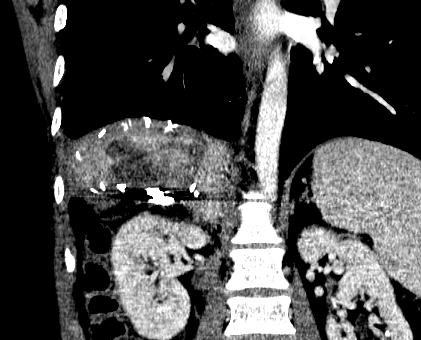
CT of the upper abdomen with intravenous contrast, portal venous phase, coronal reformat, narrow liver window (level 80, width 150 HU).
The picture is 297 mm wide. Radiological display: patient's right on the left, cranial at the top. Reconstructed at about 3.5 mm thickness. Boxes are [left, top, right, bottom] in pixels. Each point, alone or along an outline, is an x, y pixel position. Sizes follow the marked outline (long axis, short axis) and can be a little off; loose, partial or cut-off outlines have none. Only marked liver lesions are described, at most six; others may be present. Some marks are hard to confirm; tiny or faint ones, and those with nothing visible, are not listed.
- Findings: Two marked liver lesions are seen on this plane. (1) Hypoattenuating, poorly enhancing mass lesion, in the liver, at (132, 165). (2) Hypoattenuating lesion, in the liver, at (174, 133). This plane passes near its edge.
- Appearance: Lesion 1 measures about 45 HU against about 80 HU in the liver around it.
- Impression: Two liver lesions on this plane.